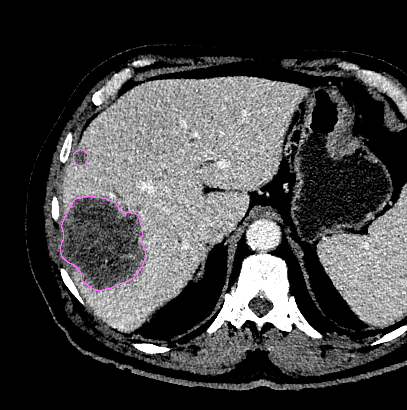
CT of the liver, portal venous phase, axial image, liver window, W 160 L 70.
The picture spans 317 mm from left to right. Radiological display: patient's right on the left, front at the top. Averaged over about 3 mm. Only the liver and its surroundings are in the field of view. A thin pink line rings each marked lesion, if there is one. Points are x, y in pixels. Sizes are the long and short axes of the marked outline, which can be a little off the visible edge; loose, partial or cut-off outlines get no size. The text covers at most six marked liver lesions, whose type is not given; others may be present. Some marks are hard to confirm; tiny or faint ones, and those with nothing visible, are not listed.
Description: Two marked liver lesions are seen on this slice. (1) Round hypoattenuating, poorly enhancing lesion, 7.5 x 6.3 cm, in the right liver lobe, at (104, 243). (2) 1.1 x 1.0 cm rounded hypoattenuating, poorly enhancing focal lesion in the right hepatic lobe, at (80, 157). Lesion 1 measures about 35 HU against about 95 HU in the liver around it.
Conclusion: Multiple liver lesions in the right lobe, up to 7.5 cm here.